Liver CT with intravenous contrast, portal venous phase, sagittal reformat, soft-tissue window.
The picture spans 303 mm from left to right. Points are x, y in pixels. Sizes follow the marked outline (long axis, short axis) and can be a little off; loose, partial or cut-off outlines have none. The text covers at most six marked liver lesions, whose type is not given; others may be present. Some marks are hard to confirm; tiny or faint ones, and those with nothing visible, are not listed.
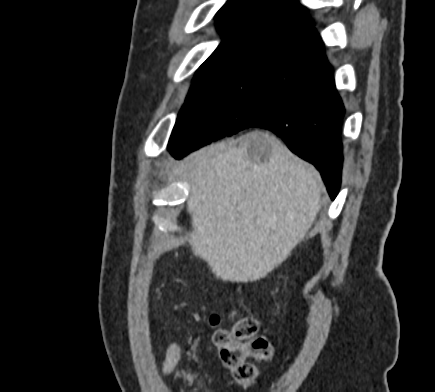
- Findings: This plane shows a round hypoattenuating, poorly enhancing focal lesion in the right hepatic lobe, abutting the liver capsule, about 23 x 22 mm.
- Appearance: Its attenuation is about 40 HU; the adjacent liver is about 90 HU.
- Impression: Round hypoattenuating, poorly enhancing focal lesion, 2.3 cm, in the right hepatic lobe.